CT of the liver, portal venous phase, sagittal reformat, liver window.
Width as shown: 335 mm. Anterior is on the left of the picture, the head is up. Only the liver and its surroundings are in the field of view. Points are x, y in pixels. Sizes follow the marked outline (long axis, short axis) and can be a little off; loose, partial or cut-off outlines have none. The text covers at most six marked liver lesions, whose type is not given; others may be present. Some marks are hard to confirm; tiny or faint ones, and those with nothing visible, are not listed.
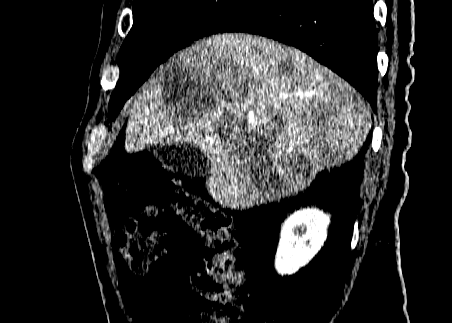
This plane shows at least four marked areas, which belong to at least two liver lesions. (1a) Poorly enhancing, hypoattenuating part, 66 x 45 mm, in the right liver lobe, at (188, 95). (1b) Poorly enhancing, hypoattenuating part in the right hepatic lobe, 73 x 51 mm overall, at (254, 146). (1c) 22 x 19 mm rounded hypoattenuating part in the right hepatic lobe, posteriorly, at (299, 166). (2) 12 x 11 mm rounded poorly enhancing, hypoattenuating lesion in the right hepatic lobe, at (285, 67). Part 1a's attenuation is about 55 HU; the adjacent liver is about 85 HU.